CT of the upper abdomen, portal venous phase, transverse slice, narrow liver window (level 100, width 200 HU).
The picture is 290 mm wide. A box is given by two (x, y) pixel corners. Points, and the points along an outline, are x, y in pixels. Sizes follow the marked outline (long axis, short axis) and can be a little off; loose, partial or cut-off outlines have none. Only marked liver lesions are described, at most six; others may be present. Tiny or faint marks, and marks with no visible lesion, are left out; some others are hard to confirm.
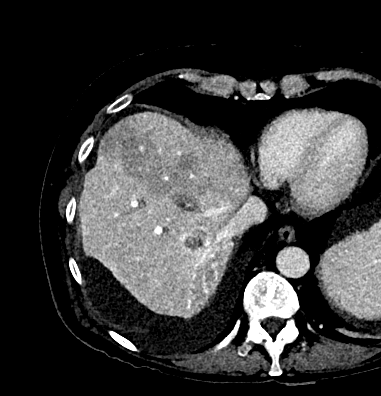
- Findings: This slice shows two marked liver lesions. (1) Large hypoattenuating mass mainly in the right lobe, at (147, 154). (2) Hypoattenuating lesion in the right liver lobe, at (195, 242). It is larger on the slices below.
- Appearance: Lesion 1's attenuation is about 105 HU; the adjacent liver is about 125 HU.
- Impression: Two liver lesions in the right lobe on this slice.